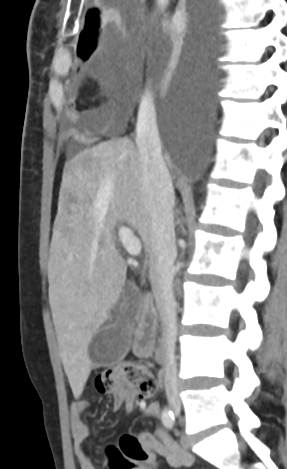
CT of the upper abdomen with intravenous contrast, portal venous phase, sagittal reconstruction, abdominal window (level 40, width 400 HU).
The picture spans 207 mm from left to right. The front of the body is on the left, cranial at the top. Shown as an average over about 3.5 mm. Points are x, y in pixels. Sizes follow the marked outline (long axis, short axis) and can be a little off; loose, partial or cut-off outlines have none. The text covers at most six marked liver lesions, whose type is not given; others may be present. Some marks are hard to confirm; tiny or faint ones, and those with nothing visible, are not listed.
An oval hypoattenuating lesion is seen in the left hepatic lobe; it measures about 16 by 12 mm on this plane. It is hypoattenuating to the liver parenchyma by about 25 HU (70 versus 95 HU).